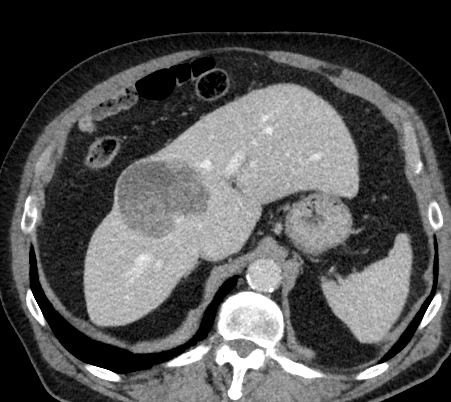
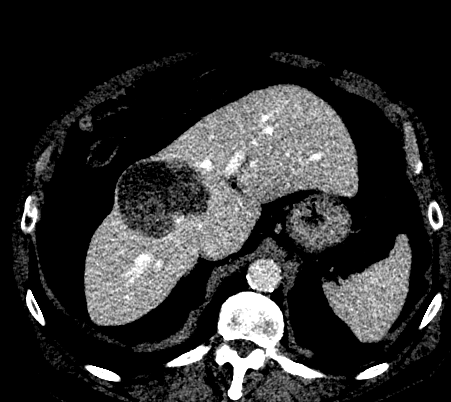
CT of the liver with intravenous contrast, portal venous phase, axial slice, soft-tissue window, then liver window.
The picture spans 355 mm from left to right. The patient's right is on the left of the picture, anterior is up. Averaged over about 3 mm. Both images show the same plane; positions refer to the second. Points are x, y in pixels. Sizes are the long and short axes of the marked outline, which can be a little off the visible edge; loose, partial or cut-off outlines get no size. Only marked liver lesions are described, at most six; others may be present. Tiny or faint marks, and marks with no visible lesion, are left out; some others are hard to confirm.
This slice shows a hypoattenuating mass in the liver, about 73 x 60 mm. It measures about 55 HU against about 130 HU in the liver around it. It is partially enhancing, ranging from about 25 to 90 HU. It is well defined.